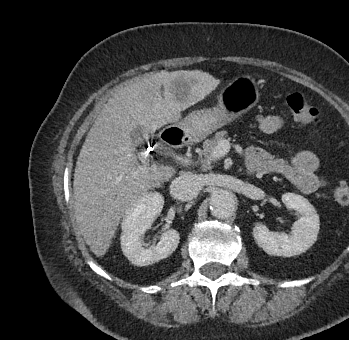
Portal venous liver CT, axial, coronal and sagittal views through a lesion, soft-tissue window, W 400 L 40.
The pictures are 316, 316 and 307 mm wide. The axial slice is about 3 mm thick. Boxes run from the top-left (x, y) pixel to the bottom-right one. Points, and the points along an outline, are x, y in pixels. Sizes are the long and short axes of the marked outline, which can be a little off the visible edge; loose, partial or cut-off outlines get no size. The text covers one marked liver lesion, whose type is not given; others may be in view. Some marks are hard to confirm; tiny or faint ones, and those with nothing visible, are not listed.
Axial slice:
A hypoattenuating lesion is seen in the liver; it measures about 17 by 14 mm on this slice. It measures about 30 HU against about 80 HU in the liver around it. Its outline runs through 137,126 142,126 146,132 146,136 137,143 134,142 130,137 131,131.
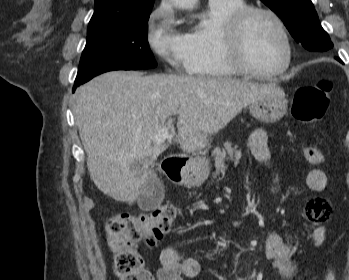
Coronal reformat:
17 by 16 mm. Its outline runs through 135,159 143,159 146,161 145,172 139,176 136,176 130,169 130,164.
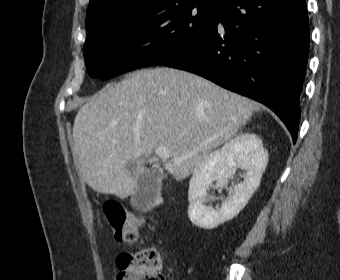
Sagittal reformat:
17 by 16 mm. Its edge follows 131,159 140,160 142,164 141,173 136,176 131,175 126,168 127,161.
IMPRESSION: The lesion has a longest axial diameter of 17 mm over all slices, spans 16 mm from top to bottom and holds about 1.9 mL.